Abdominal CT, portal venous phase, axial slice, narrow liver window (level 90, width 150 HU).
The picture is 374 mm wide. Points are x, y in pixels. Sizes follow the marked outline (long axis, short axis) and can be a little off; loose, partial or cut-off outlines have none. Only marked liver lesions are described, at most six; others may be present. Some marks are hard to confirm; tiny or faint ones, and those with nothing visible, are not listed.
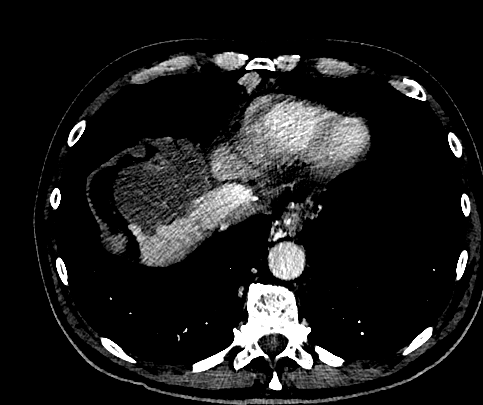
Findings: A poorly enhancing, hypoattenuating lesion is seen mostly in the right hepatic lobe, subcapsular; it measures about 75 x 61 mm on this slice. It measures about 45 HU against about 105 HU in the liver around it.
Summary: Poorly enhancing, hypoattenuating lesion mostly in the right hepatic lobe, 7.5 cm on this slice.